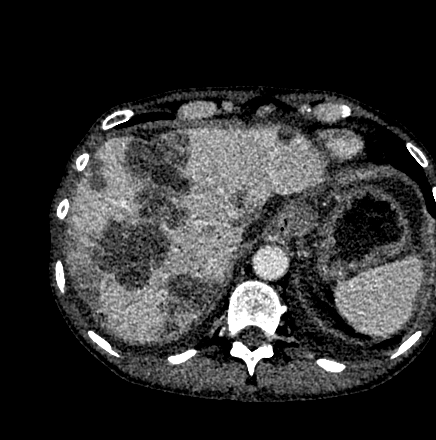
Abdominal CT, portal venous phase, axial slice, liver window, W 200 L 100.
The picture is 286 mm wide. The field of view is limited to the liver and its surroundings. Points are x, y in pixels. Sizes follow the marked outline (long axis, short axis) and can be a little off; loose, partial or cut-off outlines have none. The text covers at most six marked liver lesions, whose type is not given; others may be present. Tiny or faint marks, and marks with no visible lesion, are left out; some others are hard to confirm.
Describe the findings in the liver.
This slice shows five marked areas, which belong to four liver lesions. (1a) Hypoattenuating part, 110 by 51 mm overall, mostly in the right hepatic lobe, at (155, 160). (1b) Hypoattenuating part, in the liver, at (190, 296). (2) Hypoattenuating lesion, 21 by 11 mm, in the right liver lobe, at (96, 181). (3) 13 by 11 mm rounded hypoattenuating lesion in the liver, at (239, 199). (4) Hypoattenuating, poorly enhancing focal lesion, in the left hepatic lobe, at (286, 134). This slice passes near its upper end.
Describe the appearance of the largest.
Part 1a measures about 55 HU against about 115 HU in the liver around it. It enhances only in part, measuring from about 25 to 90 HU. It may consist of adjoining lesions. Its margin is well defined.